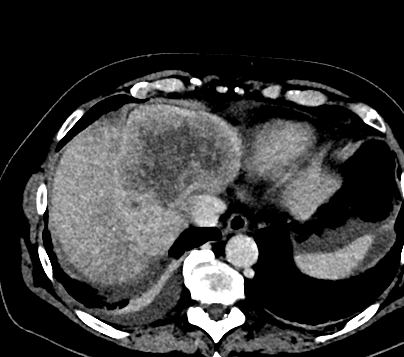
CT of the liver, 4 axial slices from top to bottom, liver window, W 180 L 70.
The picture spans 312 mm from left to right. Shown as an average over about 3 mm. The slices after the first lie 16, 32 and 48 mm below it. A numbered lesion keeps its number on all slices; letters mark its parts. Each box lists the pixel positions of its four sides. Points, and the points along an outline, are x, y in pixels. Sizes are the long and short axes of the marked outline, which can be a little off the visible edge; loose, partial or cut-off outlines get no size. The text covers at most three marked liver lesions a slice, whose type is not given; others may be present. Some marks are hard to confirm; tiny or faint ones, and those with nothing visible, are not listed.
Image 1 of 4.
This slice shows two marked areas that join into one lesion outside it. (1a) Large hypoattenuating part, in the liver, at (168, 155). (1b) 0.7 cm hypoattenuating part in the right lobe, within left=130, top=200, right=138, bottom=207. Part 1a's attenuation is about 50 HU; the adjacent liver is about 85 HU.
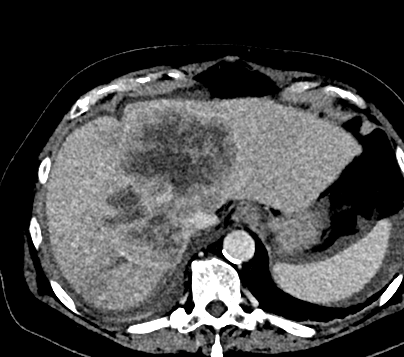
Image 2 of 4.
(1) This slice shows a lobulated hypoattenuating lesion in the liver, about 12.1 x 9.0 cm overall. It measures about 50 HU against about 85 HU in the liver around it. It is heterogeneous, ranging from about 25 to 80 HU. Its bounding box is left=106, top=108, right=236, bottom=260.
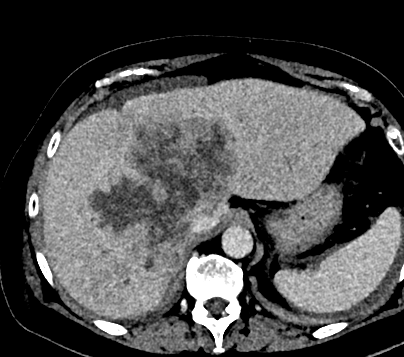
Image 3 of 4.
(1) Lobulated hypoattenuating mass lesion in the liver, about 12.8 x 8.3 cm overall. It is hypoattenuating to the liver parenchyma by about 45 HU (45 versus 90 HU). It is heterogeneous, ranging from about 20 to 75 HU. It lies within left=90, top=117, right=236, bottom=269.
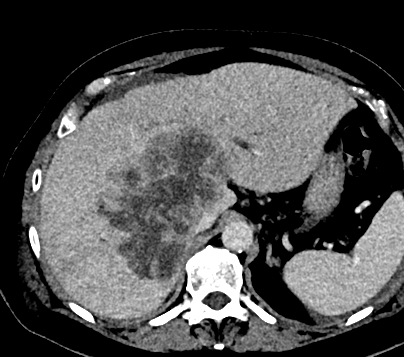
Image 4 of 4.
(1) There is a hypoattenuating lesion in the liver, measuring about 12.4 x 8.2 cm. Its attenuation is about 45 HU; the adjacent liver is about 90 HU. Its attenuation is heterogeneous, from about 25 to 80 HU. It lies within left=97, top=127, right=228, bottom=279.
Summary: Marked liver lesions in both lobes, with areas that join one another between slices.